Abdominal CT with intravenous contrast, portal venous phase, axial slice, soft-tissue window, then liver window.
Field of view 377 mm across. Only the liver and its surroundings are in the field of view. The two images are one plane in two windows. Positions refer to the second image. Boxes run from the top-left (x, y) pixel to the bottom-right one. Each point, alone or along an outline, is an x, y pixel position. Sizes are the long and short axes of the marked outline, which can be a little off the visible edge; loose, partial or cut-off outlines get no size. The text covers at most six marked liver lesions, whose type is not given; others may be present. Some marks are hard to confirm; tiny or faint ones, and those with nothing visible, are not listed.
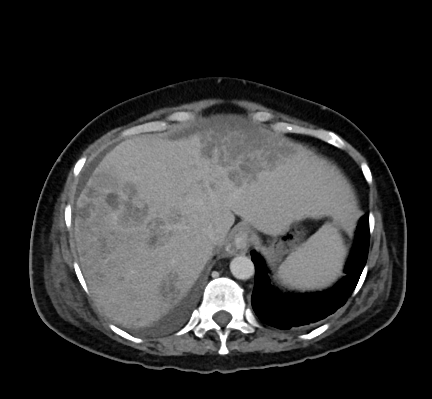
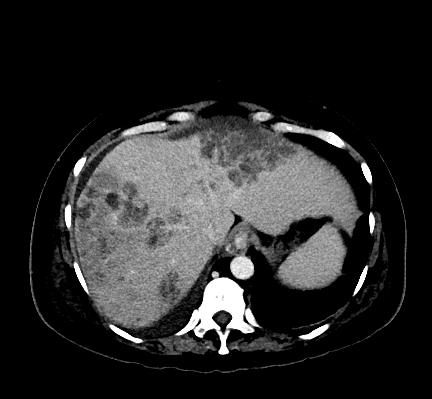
This slice shows at least five marked areas, which belong to at least three liver lesions. (1a) 86 by 60 mm hypoattenuating, poorly enhancing part in the left hepatic lobe, subcapsular, within (200, 115) to (296, 186). (1b) Hypoattenuating part, 65 by 60 mm overall, in the right liver lobe, within (75, 172) to (148, 237). (1c) Hypoattenuating part, 38 by 19 mm overall, mainly in the right lobe, outline 172,211 175,211 179,215 179,218 176,222 171,222 167,220 165,221 162,226 162,230 164,233 163,243 155,247 149,246 146,242 146,238 150,232 148,222 157,217 165,219. (2) 27 by 22 mm hypoattenuating, poorly enhancing lesion mostly in the right hepatic lobe, within (158, 272) to (182, 302). (3) Hypoattenuating focal lesion, 5 mm, in the left lobe, within (210, 183) to (214, 188). At this size, lesion 3 is too small to characterize. Part 1a's attenuation is about 45 HU; the adjacent liver is about 90 HU.